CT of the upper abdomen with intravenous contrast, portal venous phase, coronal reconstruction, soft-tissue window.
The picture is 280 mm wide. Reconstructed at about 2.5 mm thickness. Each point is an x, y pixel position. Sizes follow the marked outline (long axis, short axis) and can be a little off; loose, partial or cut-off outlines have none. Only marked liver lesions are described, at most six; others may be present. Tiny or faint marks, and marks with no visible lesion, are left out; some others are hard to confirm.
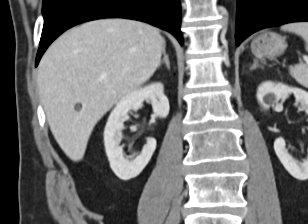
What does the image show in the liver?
There is a hypoattenuating lesion in the right lobe, measuring about 10 x 8 mm.
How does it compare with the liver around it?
It is hypoattenuating to the liver parenchyma by about 105 HU (15 versus 120 HU). It is well circumscribed.
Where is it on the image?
Location on the image: (78, 105).